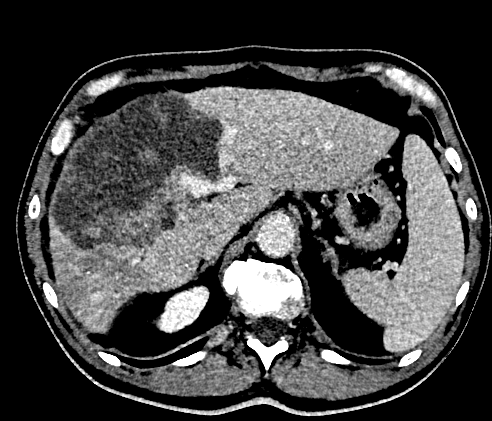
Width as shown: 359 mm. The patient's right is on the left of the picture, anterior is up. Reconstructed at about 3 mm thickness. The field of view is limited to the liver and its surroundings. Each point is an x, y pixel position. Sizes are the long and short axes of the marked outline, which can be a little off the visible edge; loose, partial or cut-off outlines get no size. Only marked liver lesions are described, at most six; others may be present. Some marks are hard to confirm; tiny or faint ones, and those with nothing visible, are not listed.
CT abdomen, portal venous phase, axial slice, liver window.
Lobulated hypoattenuating, poorly enhancing mass mainly in the right lobe, about 144 x 94 mm overall. Its attenuation is about 35 HU; the adjacent liver is about 90 HU. It may consist of adjoining lesions.